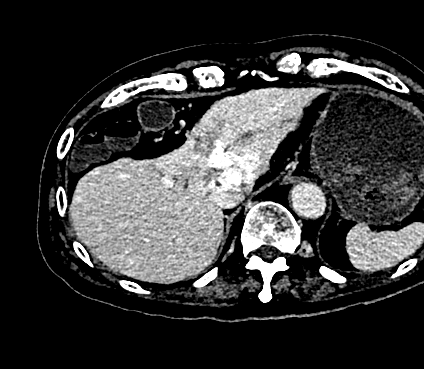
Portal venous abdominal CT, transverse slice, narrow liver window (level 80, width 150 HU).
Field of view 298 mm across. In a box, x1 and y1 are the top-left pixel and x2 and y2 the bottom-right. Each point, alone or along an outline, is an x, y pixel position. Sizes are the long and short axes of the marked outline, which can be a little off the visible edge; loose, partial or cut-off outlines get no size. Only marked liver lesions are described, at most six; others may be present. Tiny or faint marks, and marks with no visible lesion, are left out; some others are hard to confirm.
{"findings": "Ovoid heterogeneous mass in the liver, about 4.2 x 3.2 cm.", "appearance": "A markedly hyperattenuating focus of over 300 HU lies within it at (219, 149).", "position": "Its outline runs through 219,141 229,141 233,143 239,150 248,152 259,161 262,170 260,178 256,183 250,186 243,186 226,190 217,187 210,178 205,177 206,153 214,143.", "impression": "Ovoid heterogeneous mass, 4.2 cm, in the liver."}